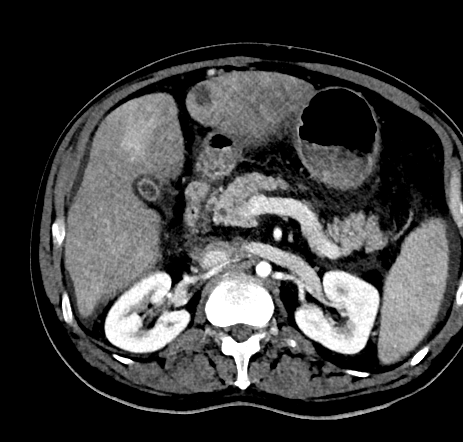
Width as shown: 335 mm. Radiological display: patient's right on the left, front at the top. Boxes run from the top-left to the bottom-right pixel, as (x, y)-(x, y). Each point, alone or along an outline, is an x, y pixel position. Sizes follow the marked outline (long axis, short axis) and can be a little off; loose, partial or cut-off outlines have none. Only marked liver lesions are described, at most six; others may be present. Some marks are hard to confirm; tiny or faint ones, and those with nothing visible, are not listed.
CT abdomen, transverse slice, liver window.
Findings: This slice shows a hypoattenuating focal lesion in the left lobe. This slice passes near its lower end. It measures about 30 HU against about 75 HU in the liver around it. It lies at (202, 97).
Summary: Hypoattenuating focal lesion in the left lobe on this slice.